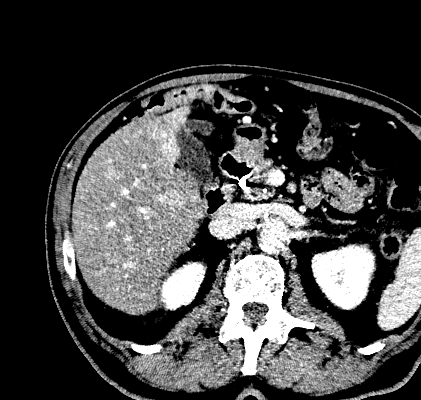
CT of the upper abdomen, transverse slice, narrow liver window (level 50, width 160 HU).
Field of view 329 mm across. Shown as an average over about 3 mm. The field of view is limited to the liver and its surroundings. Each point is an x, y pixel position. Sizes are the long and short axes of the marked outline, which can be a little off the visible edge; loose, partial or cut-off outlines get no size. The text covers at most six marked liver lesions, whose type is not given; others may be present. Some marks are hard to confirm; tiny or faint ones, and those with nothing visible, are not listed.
Findings: There is a hyperattenuating focal lesion in the liver. It is hyperattenuating to the liver parenchyma by about 25 HU (100 versus 75 HU). Location on the image: (171, 151).
Summary: Hyperattenuating focal lesion in the liver.